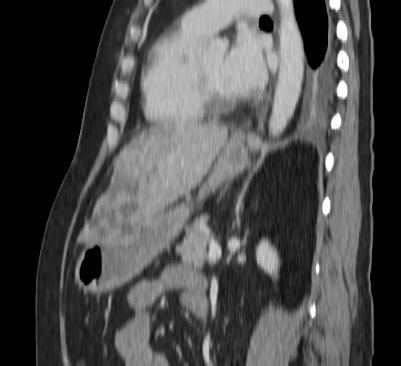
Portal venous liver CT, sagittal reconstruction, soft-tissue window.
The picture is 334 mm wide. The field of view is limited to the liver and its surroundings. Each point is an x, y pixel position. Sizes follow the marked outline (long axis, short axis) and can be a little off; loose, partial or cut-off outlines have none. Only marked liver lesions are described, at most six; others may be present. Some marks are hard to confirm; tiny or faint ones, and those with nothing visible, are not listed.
There is a large hypoattenuating mass lesion in the left liver lobe, subcapsular. It measures about 55 HU against about 80 HU in the liver around it. It enhances only in part, measuring from about 20 to 85 HU. It may consist of adjoining lesions. It lies at (112, 220).